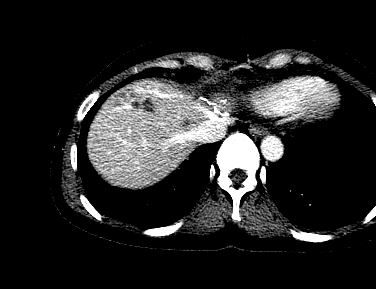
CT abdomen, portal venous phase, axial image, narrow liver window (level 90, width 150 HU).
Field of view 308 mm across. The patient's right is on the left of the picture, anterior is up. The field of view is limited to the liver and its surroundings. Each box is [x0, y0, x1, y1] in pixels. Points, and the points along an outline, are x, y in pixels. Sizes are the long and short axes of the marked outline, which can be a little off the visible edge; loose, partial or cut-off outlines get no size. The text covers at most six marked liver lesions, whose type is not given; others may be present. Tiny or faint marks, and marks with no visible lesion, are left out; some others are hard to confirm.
On this image: Two focal liver lesions are marked on this slice. (1) Hypoattenuating, poorly enhancing lesion, in the right lobe, anteriorly, at (148, 105). (2) Hypoattenuating lesion, in the liver, at (187, 123). Lesion 1 measures about 55 HU against about 115 HU in the liver around it. It is well defined.
IMPRESSION: Multiple liver lesions.